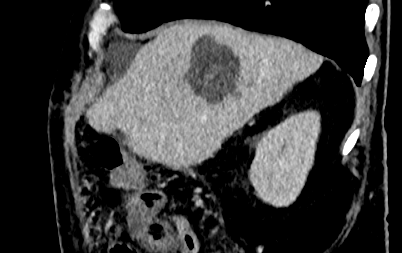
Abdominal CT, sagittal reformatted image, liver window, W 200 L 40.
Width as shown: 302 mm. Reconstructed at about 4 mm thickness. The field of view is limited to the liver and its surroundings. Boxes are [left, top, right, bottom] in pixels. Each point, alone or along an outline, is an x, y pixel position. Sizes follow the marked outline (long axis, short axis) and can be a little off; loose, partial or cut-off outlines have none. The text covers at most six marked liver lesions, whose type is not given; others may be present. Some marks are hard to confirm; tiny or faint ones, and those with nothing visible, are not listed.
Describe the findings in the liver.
There is a hypoattenuating lesion in the right lobe, measuring about 5.2 x 4.2 cm.
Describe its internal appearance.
It measures about 10 HU against about 65 HU in the liver around it. It is well circumscribed.
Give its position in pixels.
Location on the image: [185, 36, 239, 104].